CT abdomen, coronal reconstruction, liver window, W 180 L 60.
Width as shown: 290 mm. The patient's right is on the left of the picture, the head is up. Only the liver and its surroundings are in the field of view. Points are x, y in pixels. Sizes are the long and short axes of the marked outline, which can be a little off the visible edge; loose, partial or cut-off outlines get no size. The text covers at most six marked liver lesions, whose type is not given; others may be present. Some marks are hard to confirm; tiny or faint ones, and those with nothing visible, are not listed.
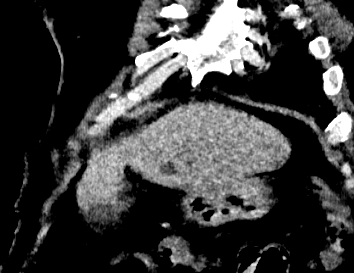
There is a hypoattenuating lesion in the liver, measuring about 1.4 x 1.2 cm. Its attenuation is about 25 HU; the adjacent liver is about 75 HU. It lies at (169, 169).